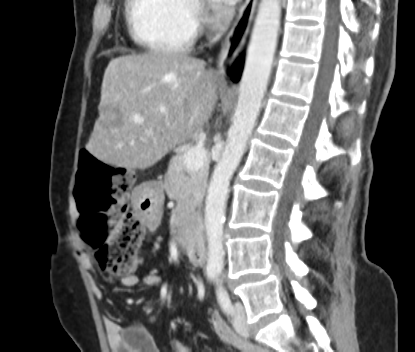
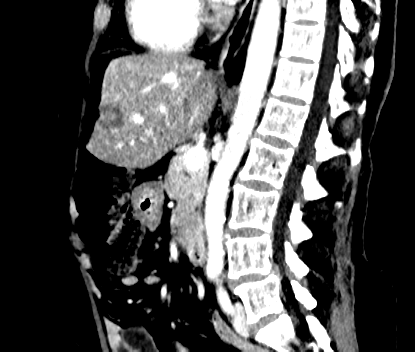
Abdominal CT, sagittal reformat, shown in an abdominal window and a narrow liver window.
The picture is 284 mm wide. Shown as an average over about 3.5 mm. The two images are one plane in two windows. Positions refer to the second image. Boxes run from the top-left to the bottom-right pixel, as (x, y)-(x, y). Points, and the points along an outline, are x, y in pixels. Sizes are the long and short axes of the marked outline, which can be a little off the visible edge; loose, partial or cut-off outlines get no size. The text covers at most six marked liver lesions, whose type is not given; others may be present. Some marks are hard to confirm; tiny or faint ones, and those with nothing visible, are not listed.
This plane shows a hypoattenuating focal lesion in the left lobe, subcapsular, about 21 by 18 mm. Its attenuation is about 70 HU; the adjacent liver is about 100 HU. Its edge follows (102, 105) (118, 106) (122, 111) (125, 112) (126, 122) (122, 126) (111, 127) (110, 129) (105, 129) (102, 127) (99, 123) (101, 117) (100, 108).